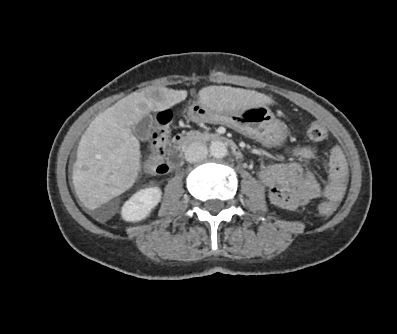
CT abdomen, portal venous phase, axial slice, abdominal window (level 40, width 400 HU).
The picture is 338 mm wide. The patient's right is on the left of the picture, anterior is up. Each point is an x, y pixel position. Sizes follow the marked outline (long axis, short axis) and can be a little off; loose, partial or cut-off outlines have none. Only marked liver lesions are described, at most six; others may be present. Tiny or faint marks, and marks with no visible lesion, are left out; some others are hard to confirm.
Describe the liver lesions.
Three marked liver lesions are seen on this slice. (1) 1.5 x 1.1 cm hypoattenuating, poorly enhancing lesion in the liver, at (155, 96). (2) 0.6 cm hypoattenuating lesion in the right lobe, toward the front, at (143, 106). (3) Hypoattenuating lesion in the right lobe, at (85, 167). It is larger on the slices above. Lesion 2 is too small to characterize.
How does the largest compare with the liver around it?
Lesion 1 measures about 60 HU against about 95 HU in the liver around it.